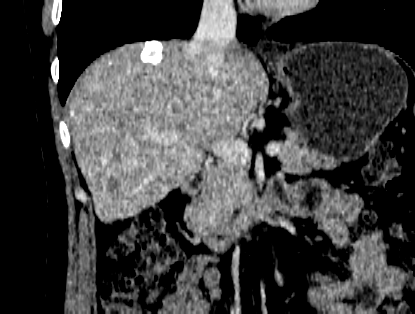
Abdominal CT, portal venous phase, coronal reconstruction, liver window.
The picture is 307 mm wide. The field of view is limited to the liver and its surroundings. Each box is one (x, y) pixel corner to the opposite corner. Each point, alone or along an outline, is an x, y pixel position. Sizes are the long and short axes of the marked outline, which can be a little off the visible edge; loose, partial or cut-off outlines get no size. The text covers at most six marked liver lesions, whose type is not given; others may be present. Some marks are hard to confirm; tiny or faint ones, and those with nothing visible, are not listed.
FINDINGS: This plane shows two marked liver lesions. (1) Markedly hyperattenuating lesion, 1.9 x 1.5 cm, in the right hepatic lobe, abutting the liver capsule, within (141, 41) to (161, 64). (2) 1.1 x 0.9 cm hypoattenuating focal lesion in the right lobe, within (107, 178) to (119, 191). Lesion 1 contains markedly hyperattenuating material (over 300 HU) at (149, 45).
Impression: Multiple liver lesions in the right lobe, up to 1.9 cm here.